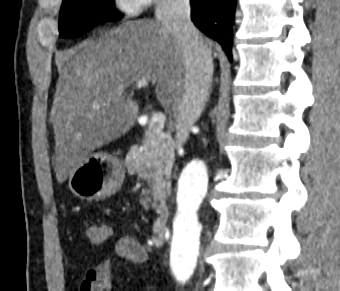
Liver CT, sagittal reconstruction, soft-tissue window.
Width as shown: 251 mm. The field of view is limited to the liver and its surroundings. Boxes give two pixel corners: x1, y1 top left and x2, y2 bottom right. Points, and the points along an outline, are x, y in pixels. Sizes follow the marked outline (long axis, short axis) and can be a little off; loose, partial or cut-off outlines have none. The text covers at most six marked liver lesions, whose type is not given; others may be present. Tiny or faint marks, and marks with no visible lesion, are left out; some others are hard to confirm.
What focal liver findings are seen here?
Lesion in the left lobe.
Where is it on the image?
It lies at (91, 77).